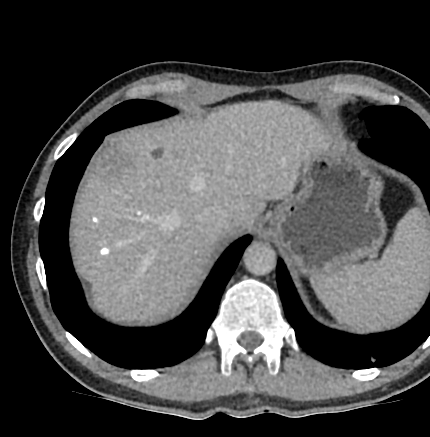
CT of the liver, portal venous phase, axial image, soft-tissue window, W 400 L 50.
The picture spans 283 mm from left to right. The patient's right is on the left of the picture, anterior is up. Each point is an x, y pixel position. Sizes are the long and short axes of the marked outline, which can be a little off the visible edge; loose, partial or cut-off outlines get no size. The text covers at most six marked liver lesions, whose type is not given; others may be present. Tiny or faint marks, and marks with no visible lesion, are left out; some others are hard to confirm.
Description: This slice shows at least two marked liver lesions. (1) Hypoattenuating focal lesion, 2.8 x 2.6 cm, in the right lobe, subcapsular, at (114, 161). (2) 0.8 x 0.6 cm hypoattenuating lesion in the liver, at (157, 153). At this size, lesion 2 is too small to characterize. Lesion 1's attenuation is about 70 HU; the adjacent liver is about 95 HU.
Summary: Multiple liver lesions, up to 2.8 cm here.